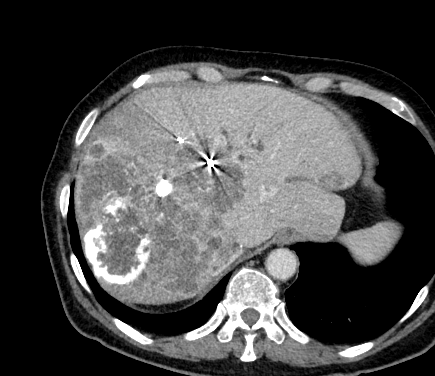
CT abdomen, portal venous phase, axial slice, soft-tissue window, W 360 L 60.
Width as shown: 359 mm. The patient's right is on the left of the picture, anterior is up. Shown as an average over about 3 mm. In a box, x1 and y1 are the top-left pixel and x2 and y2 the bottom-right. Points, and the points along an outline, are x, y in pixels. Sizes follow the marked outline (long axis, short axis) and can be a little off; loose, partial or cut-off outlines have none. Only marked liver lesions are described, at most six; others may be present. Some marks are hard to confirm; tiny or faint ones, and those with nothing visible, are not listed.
On this image: This slice shows at least two marked liver lesions. (1) Large heterogeneous lesion, in the liver, abutting the liver capsule, at (148, 238). (2) 2.1 x 1.6 cm oval hypoattenuating lesion in the left lobe, within x1=319 y1=171 x2=343 y2=190. A markedly hyperattenuating focus of over 500 HU lies within lesion 1 at (91, 251).
IMPRESSION: Multiple liver lesions in both lobes.